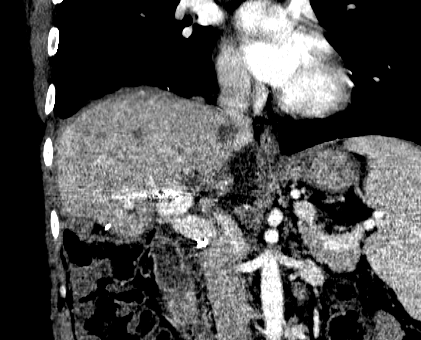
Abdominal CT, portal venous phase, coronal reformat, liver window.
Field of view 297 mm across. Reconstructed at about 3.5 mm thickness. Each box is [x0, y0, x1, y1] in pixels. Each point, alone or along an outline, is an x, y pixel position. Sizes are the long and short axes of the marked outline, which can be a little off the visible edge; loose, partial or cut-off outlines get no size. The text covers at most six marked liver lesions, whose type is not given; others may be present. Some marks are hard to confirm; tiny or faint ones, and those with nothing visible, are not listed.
Three focal liver lesions are marked on this plane. (1) Rounded poorly enhancing, hypoattenuating lesion, 16 x 14 mm, in the liver, within [216, 123, 237, 142]. (2) Hypoattenuating, poorly enhancing lesion in the liver, at (192, 179). (3) Hypoattenuating lesion, in the liver, at (137, 134). This plane passes near its edge. Lesion 1 is hypoattenuating to the liver parenchyma by about 40 HU (50 versus 90 HU).